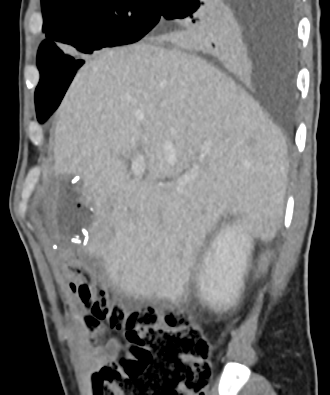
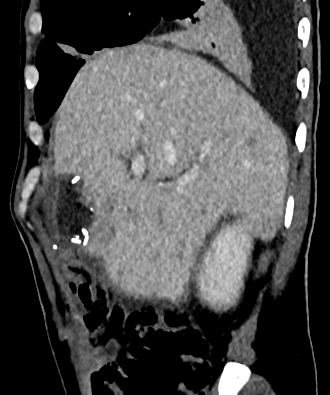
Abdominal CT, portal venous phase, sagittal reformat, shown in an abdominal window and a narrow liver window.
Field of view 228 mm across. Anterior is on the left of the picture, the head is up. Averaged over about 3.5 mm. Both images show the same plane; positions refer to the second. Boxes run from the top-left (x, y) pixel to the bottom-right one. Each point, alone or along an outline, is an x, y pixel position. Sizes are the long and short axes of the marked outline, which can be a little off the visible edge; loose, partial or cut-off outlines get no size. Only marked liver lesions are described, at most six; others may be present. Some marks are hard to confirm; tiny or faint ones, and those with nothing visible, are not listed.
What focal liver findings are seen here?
A hypoattenuating lesion is seen in the right lobe, toward the back; it measures about 5 mm on this plane. At this size it is too small to characterize.
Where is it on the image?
It lies within (248, 139) to (254, 144).